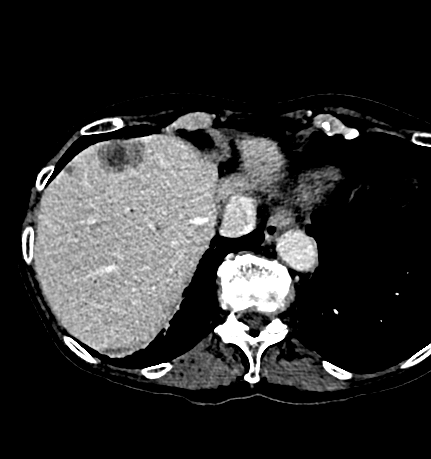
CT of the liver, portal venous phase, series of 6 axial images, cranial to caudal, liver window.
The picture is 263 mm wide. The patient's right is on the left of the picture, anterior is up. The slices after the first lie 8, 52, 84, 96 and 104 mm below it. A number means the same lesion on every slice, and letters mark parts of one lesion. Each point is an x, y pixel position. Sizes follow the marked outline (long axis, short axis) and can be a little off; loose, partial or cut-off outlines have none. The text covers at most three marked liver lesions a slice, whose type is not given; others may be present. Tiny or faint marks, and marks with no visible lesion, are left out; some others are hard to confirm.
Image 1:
Two marked liver lesions are seen on this slice. (1) Ovoid hypoattenuating, poorly enhancing lesion, 28 x 17 mm, in the right hepatic lobe, at (117, 156). (2) Hypoattenuating lesion in the right hepatic lobe, at (70, 169). Lesion 1's attenuation is about 60 HU; the adjacent liver is about 110 HU.
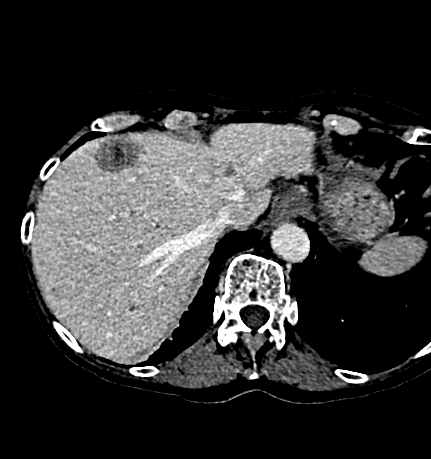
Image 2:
This slice shows two marked liver lesions. (1) 29 x 20 mm poorly enhancing, hypoattenuating lesion in the right liver lobe, at (115, 155). (3) 6 mm hypoattenuating focal lesion in the liver, at (229, 170). Lesion 3 is too small to characterize. Lesion 1 is hypoattenuating to the liver parenchyma by about 45 HU (60 versus 105 HU).
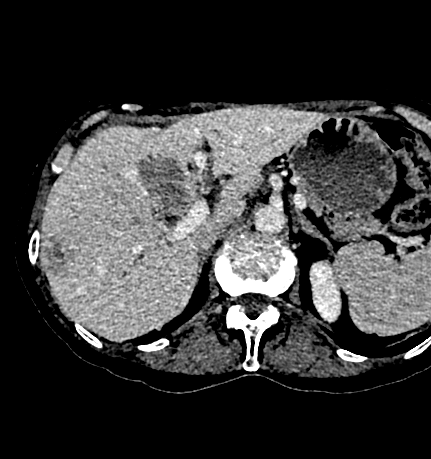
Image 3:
Two focal liver lesions are marked on this slice. (4) Ovoid hypoattenuating mass lesion, in the liver, at (164, 178). It is larger on the slices below. (5) Hypoattenuating lesion in the right hepatic lobe, at (56, 256). This slice passes near its lower end. Lesion 4 is hypoattenuating to the liver parenchyma by about 35 HU (65 versus 100 HU).
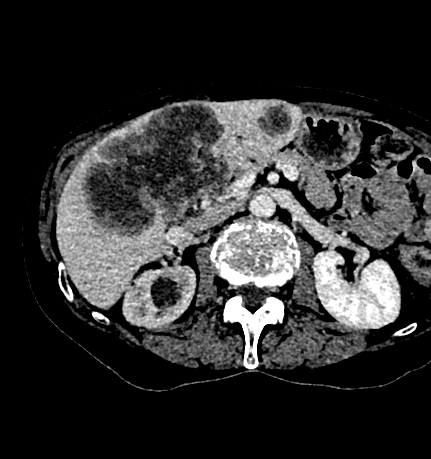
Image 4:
This slice shows at least two marked liver lesions. (4) 97 x 70 mm hypoattenuating lesion mostly in the right hepatic lobe, at (167, 166). (6) 21 x 20 mm rounded poorly enhancing, hypoattenuating focal lesion in the left lobe, at (276, 121). Lesion 4 measures about 35 HU against about 100 HU in the liver around it. It enhances only in part, measuring from about 15 to 70 HU.
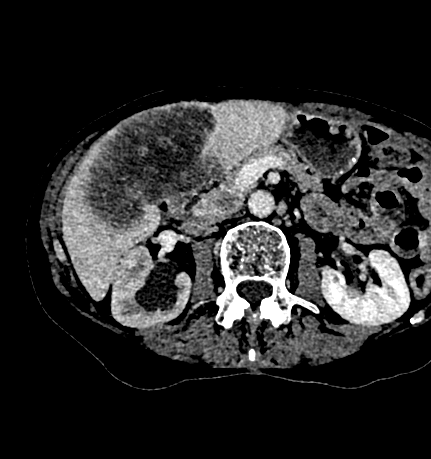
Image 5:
(4) Poorly enhancing, hypoattenuating mass mainly in the right lobe, about 95 x 64 mm. It measures about 40 HU against about 100 HU in the liver around it.
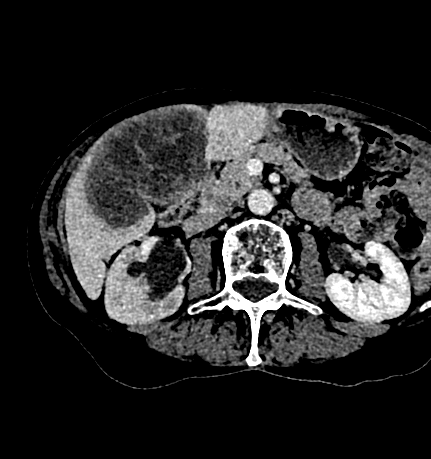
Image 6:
(4) This slice shows a poorly enhancing, hypoattenuating mass lesion mostly in the right hepatic lobe, about 89 x 58 mm. It measures about 40 HU against about 100 HU in the liver around it.
IMPRESSION: These slices show six marked liver lesions in both lobes. The largest is 9.0 x 8.0 x 8.9 cm in extent (transverse x anteroposterior x craniocaudal), about 270 mL.